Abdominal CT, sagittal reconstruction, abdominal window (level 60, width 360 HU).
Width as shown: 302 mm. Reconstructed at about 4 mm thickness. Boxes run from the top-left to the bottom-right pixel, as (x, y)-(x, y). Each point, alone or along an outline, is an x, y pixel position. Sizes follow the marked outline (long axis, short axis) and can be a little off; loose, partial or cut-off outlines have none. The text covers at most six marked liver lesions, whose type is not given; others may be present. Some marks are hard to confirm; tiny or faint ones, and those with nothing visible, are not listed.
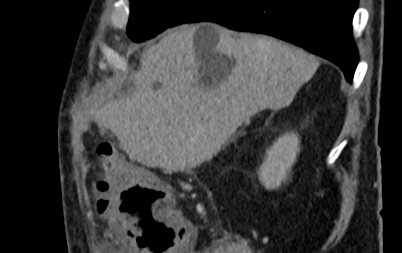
Two focal liver lesions are marked on this plane. (1) 5.0 x 2.9 cm hypoattenuating lesion in the right liver lobe, outline (203, 25) (208, 25) (209, 27) (214, 28) (217, 32) (217, 50) (233, 57) (235, 60) (235, 64) (231, 74) (218, 87) (213, 88) (212, 90) (206, 90) (205, 88) (199, 86) (197, 83) (198, 64) (195, 55) (194, 39) (197, 29) (199, 27) (202, 27). (2) 0.8 x 0.6 cm hypoattenuating focal lesion in the right liver lobe, outline (155, 81) (159, 81) (161, 83) (161, 86) (156, 90) (152, 88) (152, 84). Lesion 2 is too small to characterize. Lesion 1 measures about 5 HU against about 65 HU in the liver around it. It is well defined.